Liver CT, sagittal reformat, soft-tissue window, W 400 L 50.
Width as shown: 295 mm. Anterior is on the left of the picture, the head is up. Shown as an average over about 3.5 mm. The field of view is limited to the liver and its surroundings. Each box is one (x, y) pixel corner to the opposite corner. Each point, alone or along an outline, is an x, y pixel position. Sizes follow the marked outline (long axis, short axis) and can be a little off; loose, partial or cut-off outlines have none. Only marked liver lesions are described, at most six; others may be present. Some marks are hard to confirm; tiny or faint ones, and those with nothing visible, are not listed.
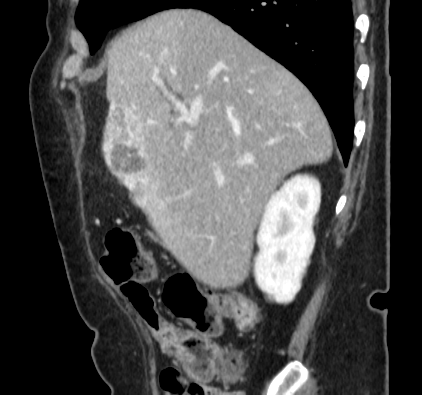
{"findings": "This plane shows a hypoattenuating lesion in the liver, about 26 by 22 mm.", "appearance": "It is heterogeneous, ranging from about 45 to 100 HU.", "position": "Its bounding box is (108, 143) to (144, 172).", "impression": "Hypoattenuating lesion in the liver, up to 2.6 cm here."}